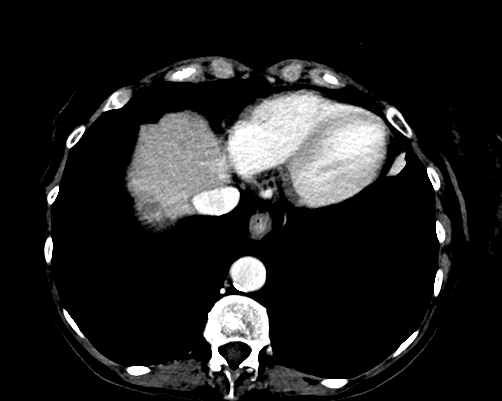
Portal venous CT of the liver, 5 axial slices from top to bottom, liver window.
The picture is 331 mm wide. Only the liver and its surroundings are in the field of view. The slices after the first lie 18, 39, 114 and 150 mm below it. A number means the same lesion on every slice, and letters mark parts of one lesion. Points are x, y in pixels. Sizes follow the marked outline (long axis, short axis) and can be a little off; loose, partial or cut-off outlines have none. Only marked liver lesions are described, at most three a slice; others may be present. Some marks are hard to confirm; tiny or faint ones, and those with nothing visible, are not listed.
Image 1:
(1) There is a hypoattenuating lesion in the liver. It is larger on the slices below. It measures about 85 HU against about 120 HU in the liver around it. Position: (146, 208).
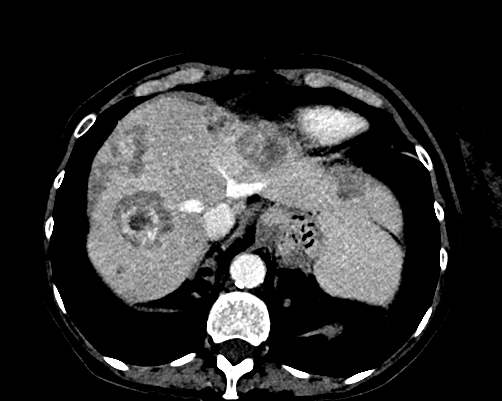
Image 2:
There are five marked areas on this slice; they are parts of four liver lesions. (2) Large hypoattenuating mass lesion in the left hepatic lobe, at (265, 148). (1a) 4.1 x 3.8 cm hypoattenuating part in the liver, at (142, 218). (1b) Lobulated hypoattenuating part, in the liver, at (123, 155). Lesion 2 is hypoattenuating to the liver parenchyma by about 30 HU (95 versus 125 HU). It enhances unevenly, from about 65 to 125 HU.
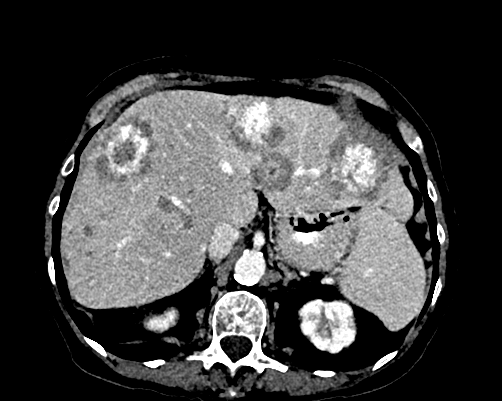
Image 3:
This slice shows six marked liver lesions. (3) Heterogeneously enhancing mass lesion, 5.5 x 5.1 cm, in the left liver lobe, at (361, 160). (2) Mass lesion with heterogeneous contrast enhancement, 6.8 x 3.7 cm, in the left liver lobe, at (254, 126). (1) 4.7 x 3.7 cm heterogeneously enhancing mass in the liver, at (124, 154). Lesion 3 ranges from about 75 to 190 HU.
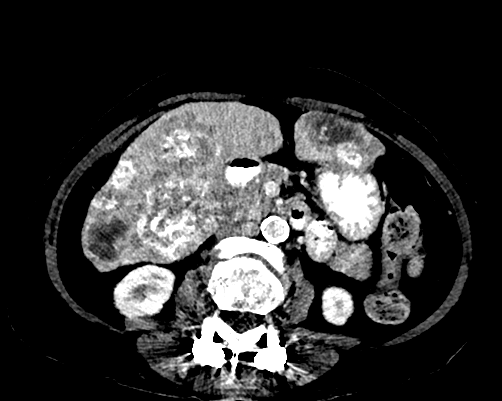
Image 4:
Two focal liver lesions are marked on this slice. (4) Large heterogeneously enhancing mass lesion, mainly in the right lobe, subcapsular, at (162, 197). (5) Mass lesion with heterogeneous contrast enhancement, 5.2 x 2.9 cm, in the left liver lobe, at (351, 147). Lesion 4's values run from about 55 to 200 HU.
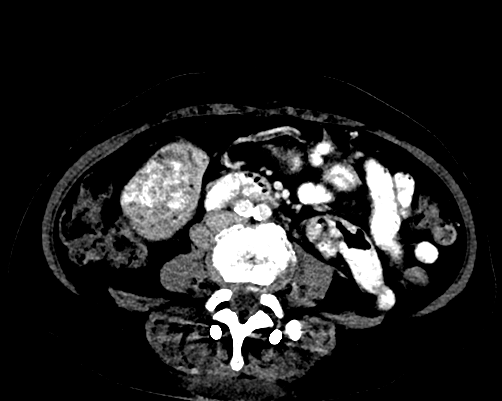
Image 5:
(4) There is an ovoid lesion mostly in the right hepatic lobe, measuring about 7.2 x 4.8 cm. It shows heterogeneous contrast enhancement, from about 75 to 190 HU.
Conclusion: Nine marked liver lesions are seen on these slices in both lobes.